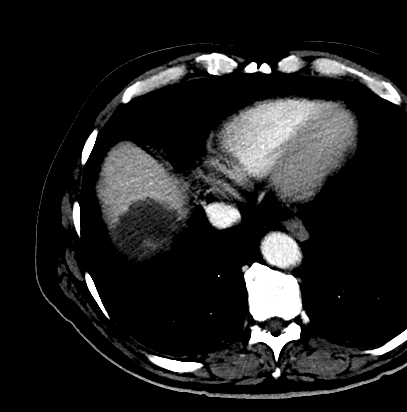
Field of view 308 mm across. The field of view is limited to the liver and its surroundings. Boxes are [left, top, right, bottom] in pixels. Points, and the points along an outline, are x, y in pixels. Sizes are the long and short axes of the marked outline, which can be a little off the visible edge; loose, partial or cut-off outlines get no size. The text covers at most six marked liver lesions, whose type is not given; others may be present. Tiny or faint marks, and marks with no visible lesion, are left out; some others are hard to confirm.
Portal venous abdominal CT, transverse slice, liver window, W 150 L 80.
{"findings": "This slice shows a hypoattenuating mass in the right lobe.", "appearance": "Its attenuation is about 30 HU; the adjacent liver is about 85 HU.", "position": "(149, 224).", "impression": "Hypoattenuating mass in the right lobe on this slice."}